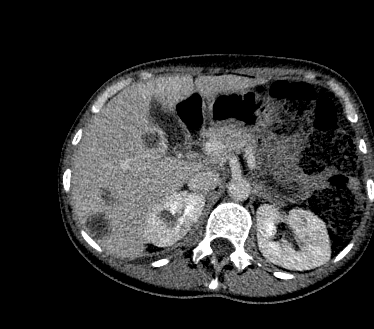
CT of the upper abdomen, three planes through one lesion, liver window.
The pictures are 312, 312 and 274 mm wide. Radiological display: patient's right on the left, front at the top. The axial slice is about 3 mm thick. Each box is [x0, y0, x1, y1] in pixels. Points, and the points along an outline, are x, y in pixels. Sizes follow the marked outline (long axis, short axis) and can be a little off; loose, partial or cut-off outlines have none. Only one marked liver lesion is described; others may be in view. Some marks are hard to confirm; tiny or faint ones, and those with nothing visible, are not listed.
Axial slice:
This slice shows a round hypoattenuating lesion in the right hepatic lobe, posteriorly, about 2.5 x 2.2 cm. It measures about 35 HU against about 90 HU in the liver around it. Its outline runs through 97,212 102,212 105,214 109,220 110,229 105,236 100,239 94,240 89,237 87,234 85,229 85,222 88,216.
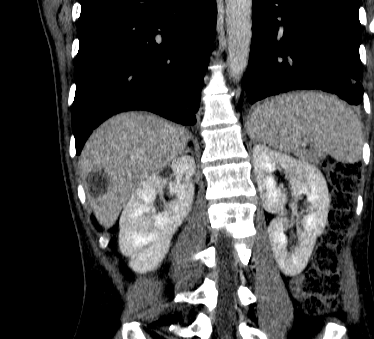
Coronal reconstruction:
2.6 x 2.1 cm. Outline: 94,168 104,169 109,176 110,180 107,190 98,197 92,197 84,190 84,182 86,176 89,171.
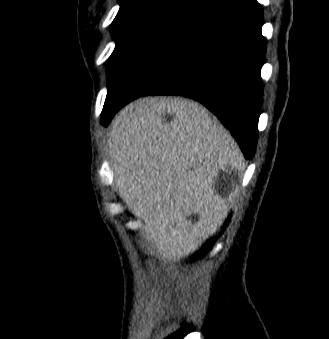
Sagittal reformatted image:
2.6 x 2.2 cm. Its edge follows 227,167 237,171 240,175 240,181 235,190 230,193 228,196 221,197 214,191 212,185 213,176 219,169.
Summary: The lesion is 2.3 x 2.5 x 2.6 cm in extent (transverse x anteroposterior x craniocaudal), about 6.6 mL.